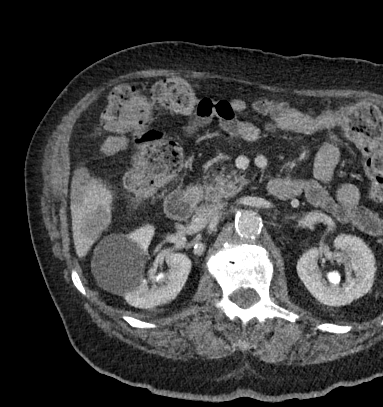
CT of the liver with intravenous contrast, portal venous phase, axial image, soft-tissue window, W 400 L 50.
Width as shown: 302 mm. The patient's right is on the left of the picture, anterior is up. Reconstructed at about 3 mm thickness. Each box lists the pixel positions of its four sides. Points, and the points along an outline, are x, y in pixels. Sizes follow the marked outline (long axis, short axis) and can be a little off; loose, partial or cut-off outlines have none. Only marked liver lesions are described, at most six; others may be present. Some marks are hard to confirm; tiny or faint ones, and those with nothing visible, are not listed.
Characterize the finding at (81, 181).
Hypoattenuating, poorly enhancing lesion in the right lobe, subcapsular. It is larger on the slices above. It measures about 50 HU against about 90 HU in the liver around it.
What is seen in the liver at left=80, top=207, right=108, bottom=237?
Oval poorly enhancing, hypoattenuating focal lesion in the right hepatic lobe, abutting the liver capsule, about 2.7 x 1.8 cm. It measures about 55 HU against about 95 HU in the liver around it.